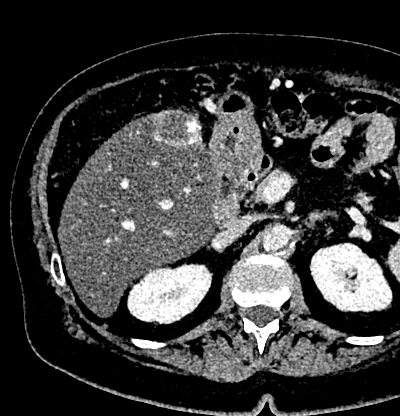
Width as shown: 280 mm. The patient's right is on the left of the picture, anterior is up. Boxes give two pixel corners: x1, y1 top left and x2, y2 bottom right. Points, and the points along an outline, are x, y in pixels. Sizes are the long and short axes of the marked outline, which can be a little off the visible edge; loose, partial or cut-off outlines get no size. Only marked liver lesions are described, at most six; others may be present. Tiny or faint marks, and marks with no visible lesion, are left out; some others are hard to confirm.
Liver CT, transverse slice, liver window.
On this image: This slice shows a heterogeneous lesion in the liver, subcapsular. It is heterogeneous, ranging from about 10 to 145 HU. Location on the image: (175, 126).
Conclusion: Heterogeneous lesion in the liver on this slice.